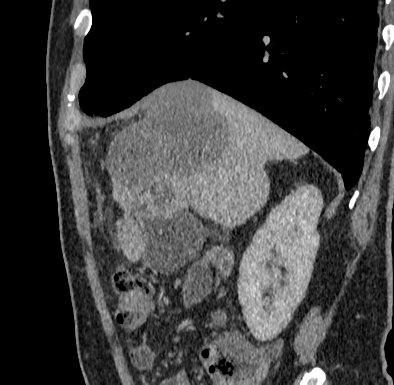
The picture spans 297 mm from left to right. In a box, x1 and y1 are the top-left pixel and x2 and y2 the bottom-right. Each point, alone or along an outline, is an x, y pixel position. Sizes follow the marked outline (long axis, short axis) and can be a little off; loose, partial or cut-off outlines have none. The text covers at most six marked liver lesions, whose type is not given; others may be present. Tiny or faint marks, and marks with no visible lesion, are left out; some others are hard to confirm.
Liver CT, sagittal reformatted image, abdominal window (level 50, width 400 HU).
A lobulated hypoattenuating lesion is seen mainly in the right lobe, abutting the liver capsule; it measures about 100 by 71 mm overall on this plane. It measures about 35 HU against about 80 HU in the liver around it. Its outline is notched, as when neighboring lesions touch. Its outline runs through 183,84 201,85 208,90 213,108 226,118 228,144 215,161 206,163 201,170 184,177 173,175 172,206 156,210 150,205 151,189 127,189 116,181 109,167 109,153 119,134 152,114 170,88.